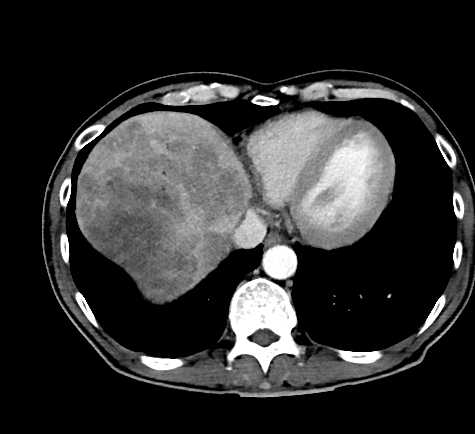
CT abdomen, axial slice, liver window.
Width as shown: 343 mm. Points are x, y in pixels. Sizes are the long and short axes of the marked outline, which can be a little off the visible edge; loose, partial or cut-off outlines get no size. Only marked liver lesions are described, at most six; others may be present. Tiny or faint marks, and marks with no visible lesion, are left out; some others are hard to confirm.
- Findings: There is a large lobulated hypoattenuating mass in the liver.
- Appearance: It measures about 65 HU against about 85 HU in the liver around it. Its outline is notched, as when neighboring lesions touch.
- Position: It lies at (144, 193).
- Impression: Large lobulated hypoattenuating mass in the liver on this slice.